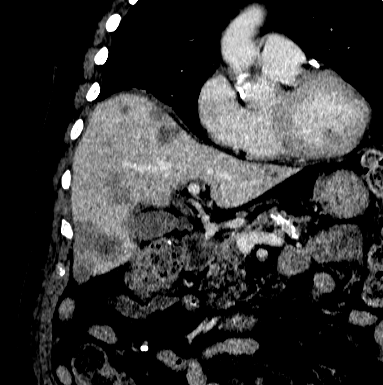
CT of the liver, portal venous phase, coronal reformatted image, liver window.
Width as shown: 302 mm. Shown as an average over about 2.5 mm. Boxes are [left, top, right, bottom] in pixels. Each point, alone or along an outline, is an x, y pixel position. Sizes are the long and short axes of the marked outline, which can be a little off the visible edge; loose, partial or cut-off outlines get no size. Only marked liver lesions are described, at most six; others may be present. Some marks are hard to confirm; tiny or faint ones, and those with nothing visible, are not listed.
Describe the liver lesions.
This plane shows at least four marked liver lesions. (1) Hypoattenuating, poorly enhancing lesion in the right hepatic lobe, abutting the liver capsule, 46 by 38 mm overall, outline 81,222 90,222 95,224 103,232 112,234 113,236 117,237 121,242 122,248 122,252 116,260 98,260 88,277 83,279 75,277 74,273 76,260 78,258 78,253 75,249 75,233 77,224. (2) Oval hypoattenuating focal lesion, in the right lobe, at (119, 193). Only its margin lies in this plane. (3) Hypoattenuating, poorly enhancing lesion, in the liver, at (167, 132). This plane passes near its edge. (4) Hypoattenuating lesion, 7 mm, in the right liver lobe, within [121, 105, 129, 113]. At this size, lesion 4 is too small to characterize.
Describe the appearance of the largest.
Lesion 1's attenuation is about 55 HU; the adjacent liver is about 95 HU. It may consist of adjoining lesions.